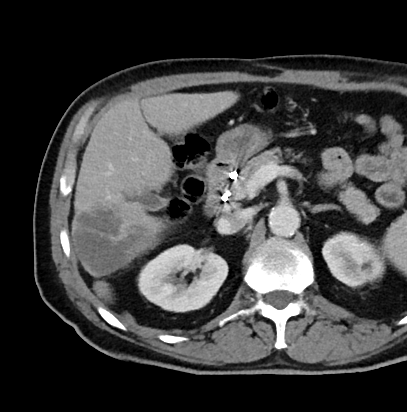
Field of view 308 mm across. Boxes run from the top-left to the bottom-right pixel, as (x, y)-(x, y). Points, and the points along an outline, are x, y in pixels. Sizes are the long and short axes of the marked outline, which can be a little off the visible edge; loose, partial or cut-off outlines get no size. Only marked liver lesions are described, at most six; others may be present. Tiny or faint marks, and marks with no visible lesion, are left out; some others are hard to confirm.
Portal venous CT of the liver, axial slice, soft-tissue window, W 350 L 50.
Description: This slice shows a rounded hypoattenuating mass lesion in the right lobe, subcapsular, about 5.9 x 5.1 cm. It is hypoattenuating to the liver parenchyma by about 55 HU (30 versus 85 HU). Location on the image: (73, 205)-(148, 274).
IMPRESSION: Rounded hypoattenuating mass lesion in the right lobe, up to 5.9 cm here.